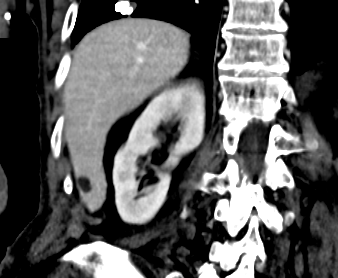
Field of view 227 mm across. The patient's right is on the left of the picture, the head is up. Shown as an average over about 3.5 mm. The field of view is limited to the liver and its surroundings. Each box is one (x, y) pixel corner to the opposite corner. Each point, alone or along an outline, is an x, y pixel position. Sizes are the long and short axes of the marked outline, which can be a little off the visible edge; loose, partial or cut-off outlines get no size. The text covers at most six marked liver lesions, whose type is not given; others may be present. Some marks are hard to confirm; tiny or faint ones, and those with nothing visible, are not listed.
Portal venous abdominal CT, coronal reformatted image, liver window, W 200 L 90.
Ovoid hypoattenuating lesion in the right hepatic lobe, about 11 x 8 mm. Its attenuation is about 10 HU; the adjacent liver is about 110 HU. It is well circumscribed. It lies within (78, 177) to (90, 192).